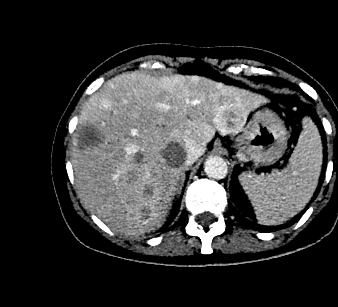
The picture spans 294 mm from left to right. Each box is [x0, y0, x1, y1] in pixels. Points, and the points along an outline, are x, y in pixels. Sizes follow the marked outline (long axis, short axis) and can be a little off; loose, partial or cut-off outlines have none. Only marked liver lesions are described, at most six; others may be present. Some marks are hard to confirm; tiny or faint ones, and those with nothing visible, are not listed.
CT abdomen, portal venous phase, transverse slice, narrow liver window (level 80, width 200 HU).
This slice shows at least six marked areas, which belong to at least four liver lesions. (1) 2.5 x 2.4 cm rounded nearly isoattenuating focal lesion mostly in the left hepatic lobe, outline 226,106 236,107 242,113 243,116 242,126 239,130 233,133 223,132 217,126 216,123 216,116 218,112. (2a) Hypoattenuating, poorly enhancing part, 2.5 x 2.2 cm, in the liver, outline 171,141 180,143 183,146 186,154 184,163 177,168 171,168 166,166 160,153 161,150. (3) 2.4 x 2.2 cm rounded poorly enhancing, hypoattenuating focal lesion in the right lobe, outline 83,125 92,125 99,130 102,134 103,140 98,146 87,148 79,147 78,130. (2b) Hypoattenuating part in the right liver lobe, at (147, 189). (2c) 1.0 x 0.9 cm round hypoattenuating, poorly enhancing part in the right hepatic lobe, outline 137,152 140,152 143,155 142,160 140,162 136,162 134,160 134,155. (4) 0.9 cm hypoattenuating focal lesion in the right hepatic lobe, toward the back, outline 144,208 149,211 148,217 146,218 142,216 141,212 142,209. Lesion 1's attenuation is about 110 HU; the adjacent liver is about 105 HU.